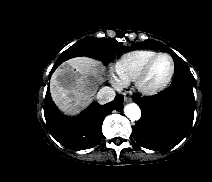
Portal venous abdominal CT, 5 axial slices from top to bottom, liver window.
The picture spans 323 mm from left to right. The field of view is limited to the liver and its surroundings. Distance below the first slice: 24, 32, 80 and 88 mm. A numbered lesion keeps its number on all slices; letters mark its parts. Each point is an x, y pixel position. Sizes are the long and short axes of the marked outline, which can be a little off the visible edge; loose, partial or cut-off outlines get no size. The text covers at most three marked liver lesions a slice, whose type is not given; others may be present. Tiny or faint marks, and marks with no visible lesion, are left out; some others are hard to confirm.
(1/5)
(1) Large hypoattenuating lesion in the liver. It is hypoattenuating to the liver parenchyma by about 20 HU (85 versus 105 HU). It could be a cluster of lesions or two adjacent lesions that have merged. Position: (71, 80).
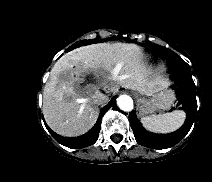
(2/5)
Two marked liver lesions are seen on this slice. (1) Large lobulated hypoattenuating mass lesion in the liver, at (83, 80). (2) Slightly hypoattenuating lesion, in the left lobe, at (151, 76). Lesion 1 measures about 85 HU against about 115 HU in the liver around it. It enhances unevenly, from about 45 to 105 HU.
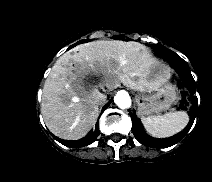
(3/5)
At least four marked liver lesions are seen on this slice. (1) Lobulated hypoattenuating mass, 102 x 62 mm overall, in the liver, at (83, 77). (2) 36 x 22 mm oval hypoattenuating mass lesion in the left hepatic lobe, at (156, 69). (3) 10 x 9 mm rounded hypoattenuating lesion in the left lobe, at (135, 78). Lesion 1 measures about 90 HU against about 115 HU in the liver around it. It may consist of adjoining lesions.
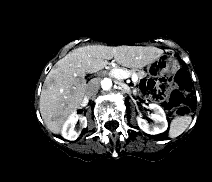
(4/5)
(4) Faintly hypoattenuating lesion in the right hepatic lobe, toward the back. It is larger on the slices below. Its attenuation is about 95 HU; the adjacent liver is about 110 HU. Location on the image: (56, 117).
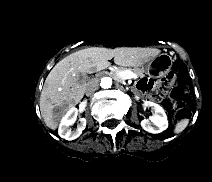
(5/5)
At least two marked liver lesions are seen on this slice. (4) Ovoid hypoattenuating mass, 34 x 20 mm, in the right hepatic lobe, at (58, 111). (5) 16 x 12 mm hypoattenuating focal lesion in the right hepatic lobe, at (81, 79). Lesion 4 is hypoattenuating to the liver parenchyma by about 30 HU (85 versus 115 HU).
Conclusion: Six marked liver lesions are seen on these slices in both lobes.